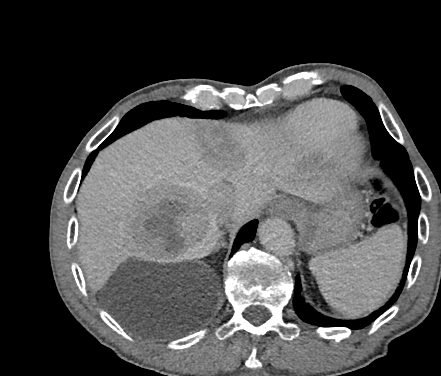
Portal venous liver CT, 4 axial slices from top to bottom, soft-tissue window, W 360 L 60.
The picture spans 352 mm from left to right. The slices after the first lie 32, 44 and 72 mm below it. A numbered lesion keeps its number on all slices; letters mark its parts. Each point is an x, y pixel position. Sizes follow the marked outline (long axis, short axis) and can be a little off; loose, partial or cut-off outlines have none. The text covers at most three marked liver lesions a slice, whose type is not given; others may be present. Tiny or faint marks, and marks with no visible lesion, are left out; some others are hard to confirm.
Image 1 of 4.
This slice shows two marked liver lesions. (1) Round hypoattenuating lesion, 6.6 x 5.9 cm, mostly in the right hepatic lobe, at (168, 219). (2) Oval hypoattenuating lesion mostly in the left hepatic lobe, at (218, 144). This slice passes near its upper end. Lesion 1 is hypoattenuating to the liver parenchyma by about 35 HU (65 versus 100 HU). It enhances only in part, measuring from about 30 to 90 HU.
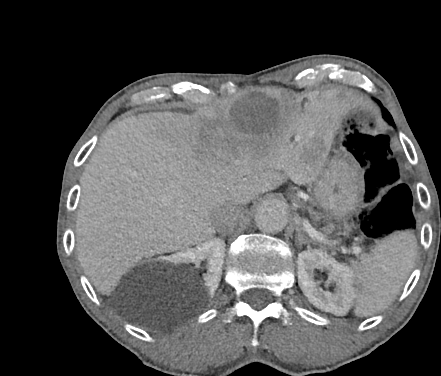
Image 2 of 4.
Two focal liver lesions are marked on this slice. (2) Hypoattenuating mass lesion, 8.5 x 5.3 cm, mainly in the left lobe, at (256, 121). (3) Hypoattenuating lesion, in the left lobe, at (312, 156). Lesion 2's attenuation is about 60 HU; the adjacent liver is about 90 HU.
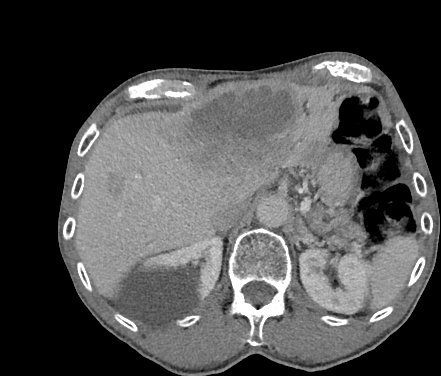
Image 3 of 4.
Three marked liver lesions are seen on this slice. (2) Ovoid hypoattenuating, poorly enhancing mass, 9.7 x 6.7 cm, mainly in the left lobe, at (233, 132). (3) 2.2 x 1.9 cm round hypoattenuating lesion in the left lobe, at (315, 153). (4) Hypoattenuating lesion, 1.9 x 1.6 cm, in the right lobe, at (115, 184). Lesion 2 is hypoattenuating to the liver parenchyma by about 40 HU (45 versus 85 HU).
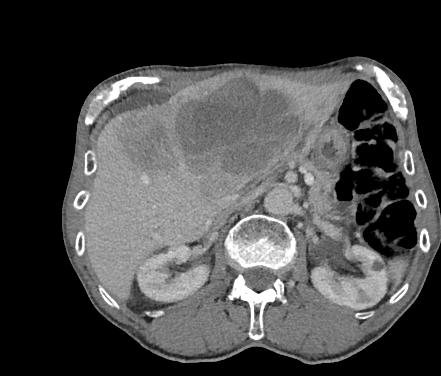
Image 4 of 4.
(2) Lobulated poorly enhancing, hypoattenuating mass in the liver, about 15.0 x 9.1 cm overall. Its attenuation is about 50 HU; the adjacent liver is about 90 HU. Its outline is notched, as when neighboring lesions touch.
Conclusion: Four marked liver lesions are seen on these slices in both lobes.